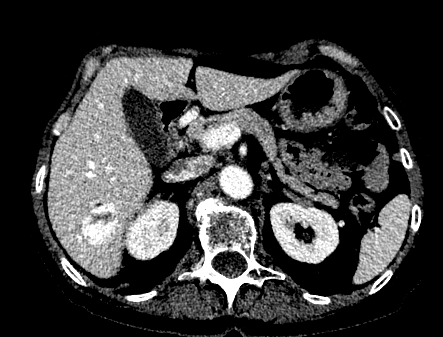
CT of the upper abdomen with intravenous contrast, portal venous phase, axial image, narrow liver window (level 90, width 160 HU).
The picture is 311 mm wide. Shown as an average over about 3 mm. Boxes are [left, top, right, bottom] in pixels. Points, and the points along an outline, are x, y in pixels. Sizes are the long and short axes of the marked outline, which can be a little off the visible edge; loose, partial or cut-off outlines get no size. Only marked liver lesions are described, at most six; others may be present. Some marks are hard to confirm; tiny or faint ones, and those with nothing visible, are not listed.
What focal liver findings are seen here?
There is a rounded heterogeneously enhancing lesion in the right lobe, posteriorly, measuring about 3.3 x 2.9 cm.
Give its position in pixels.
Position: [81, 205, 119, 245].